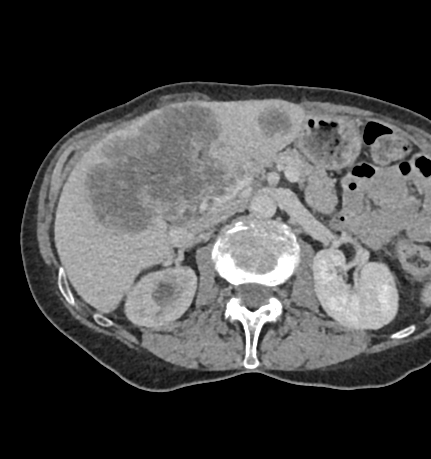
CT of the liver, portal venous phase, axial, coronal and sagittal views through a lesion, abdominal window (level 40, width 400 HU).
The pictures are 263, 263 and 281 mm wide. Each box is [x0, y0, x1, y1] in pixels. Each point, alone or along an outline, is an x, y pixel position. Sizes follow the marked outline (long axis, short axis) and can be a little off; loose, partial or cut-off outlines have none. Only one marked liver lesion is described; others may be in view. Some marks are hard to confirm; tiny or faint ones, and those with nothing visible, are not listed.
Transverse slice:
A rounded poorly enhancing, hypoattenuating lesion is seen in the left liver lobe; it measures about 2.1 x 2.0 cm on this slice. It is hypoattenuating to the liver parenchyma by about 55 HU (45 versus 100 HU). Its outline runs through 273,105 279,105 284,108 291,120 292,125 290,130 281,136 265,135 258,122 262,112.
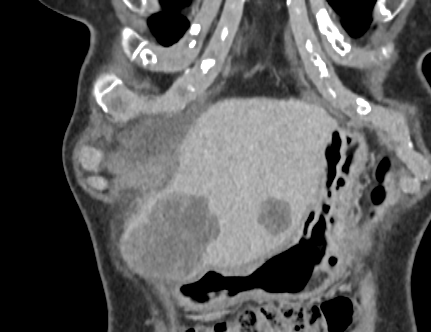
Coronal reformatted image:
2.4 x 2.1 cm. Its edge follows 267,198 278,198 279,200 285,201 291,211 290,225 287,230 278,235 273,235 266,230 258,218 260,204.
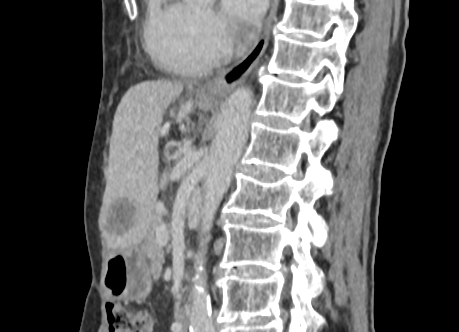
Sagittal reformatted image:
2.4 x 2.0 cm. Its edge follows 116,198 128,198 135,204 137,209 134,225 122,235 117,235 116,233 106,230 104,225 108,206 111,201.
Impression: The lesion is 2.1 x 2.1 x 2.3 cm in extent (transverse x anteroposterior x craniocaudal), about 5 mL.